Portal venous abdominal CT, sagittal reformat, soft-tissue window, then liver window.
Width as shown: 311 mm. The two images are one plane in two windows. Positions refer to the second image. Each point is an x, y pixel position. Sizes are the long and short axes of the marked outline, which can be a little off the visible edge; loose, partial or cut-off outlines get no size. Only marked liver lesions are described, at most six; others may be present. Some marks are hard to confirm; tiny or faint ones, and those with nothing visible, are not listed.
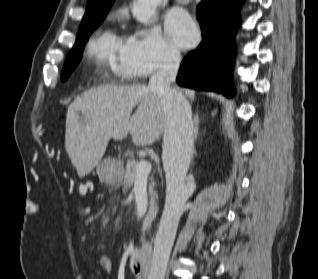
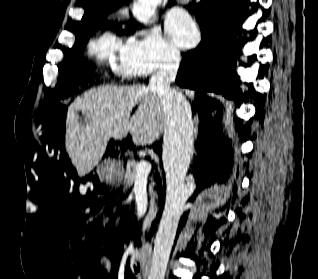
On this image: This plane shows an ovoid hypoattenuating focal lesion in the left hepatic lobe, about 1.4 x 0.9 cm. Its attenuation is about 35 HU; the adjacent liver is about 85 HU. Location on the image: (82, 117).
IMPRESSION: Ovoid hypoattenuating focal lesion in the left hepatic lobe, 1.4 cm on this plane.